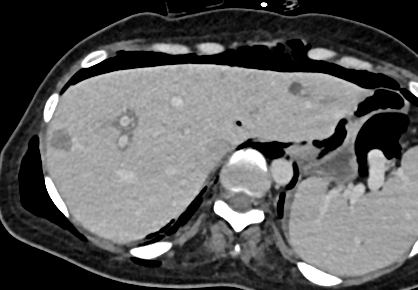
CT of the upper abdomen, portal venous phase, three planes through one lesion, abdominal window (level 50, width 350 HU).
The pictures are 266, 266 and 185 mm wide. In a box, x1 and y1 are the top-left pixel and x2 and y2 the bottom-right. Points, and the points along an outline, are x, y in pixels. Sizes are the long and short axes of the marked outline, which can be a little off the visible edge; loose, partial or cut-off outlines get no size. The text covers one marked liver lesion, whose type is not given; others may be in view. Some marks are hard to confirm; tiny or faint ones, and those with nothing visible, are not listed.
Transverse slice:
Rounded hypoattenuating, poorly enhancing focal lesion in the right lobe, about 15 x 14 mm. Its attenuation is about 55 HU; the adjacent liver is about 100 HU. Location on the image: x1=50 y1=129 x2=71 y2=151.
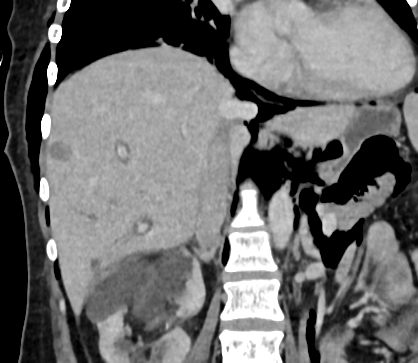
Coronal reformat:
15 x 14 mm. Location on the image: x1=50 y1=141 x2=71 y2=161.
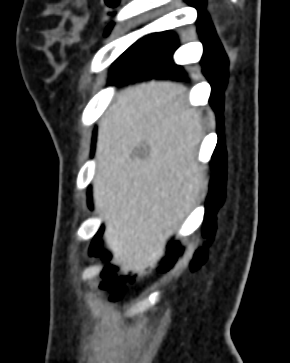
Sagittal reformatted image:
16 x 12 mm. Position: x1=129 y1=141 x2=151 y2=161.
IMPRESSION: The lesion has a longest axial diameter of 16 mm over all slices, spans 13 mm from top to bottom and holds about 1.3 mL.